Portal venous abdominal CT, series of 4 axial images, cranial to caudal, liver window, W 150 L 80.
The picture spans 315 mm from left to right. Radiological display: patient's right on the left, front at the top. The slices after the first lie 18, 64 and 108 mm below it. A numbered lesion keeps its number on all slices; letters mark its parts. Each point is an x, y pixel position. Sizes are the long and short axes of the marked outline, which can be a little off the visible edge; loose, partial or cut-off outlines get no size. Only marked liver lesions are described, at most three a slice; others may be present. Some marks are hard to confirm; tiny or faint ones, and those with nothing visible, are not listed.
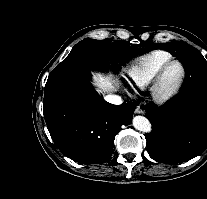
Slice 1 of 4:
(1) This slice shows a hypoattenuating lesion in the left hepatic lobe. This slice passes near its upper end. It measures about 85 HU against about 110 HU in the liver around it. It lies at (115, 82).
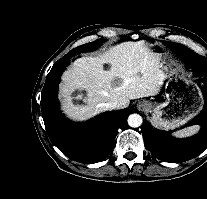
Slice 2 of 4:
Four marked liver lesions are seen on this slice. (2) 2.9 x 2.8 cm rounded hypoattenuating focal lesion mostly in the right hepatic lobe, at (79, 97). (1) 2.0 x 1.7 cm hypoattenuating lesion mostly in the left hepatic lobe, at (116, 82). (3) 1.4 x 1.3 cm rounded poorly enhancing, hypoattenuating lesion in the left hepatic lobe, at (107, 66). Lesion 2 is hypoattenuating to the liver parenchyma by about 50 HU (60 versus 110 HU).
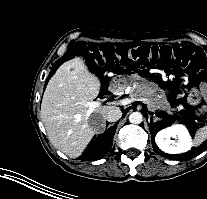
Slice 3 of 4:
Two marked liver lesions are seen on this slice. (4) 3.3 x 2.7 cm hypoattenuating mass lesion in the right hepatic lobe, at (96, 122). (5) Hypoattenuating lesion in the right hepatic lobe, anteriorly, at (71, 69). Lesion 4's attenuation is about 70 HU; the adjacent liver is about 110 HU.
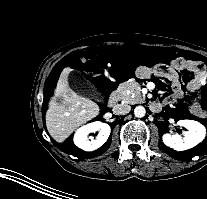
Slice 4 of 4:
(6) A rounded hypoattenuating lesion is seen in the right hepatic lobe. This slice passes near its upper end. It is hypoattenuating to the liver parenchyma by about 35 HU (70 versus 105 HU). Location on the image: (59, 100).
Summary: Seven marked liver lesions are seen on these slices in both lobes. The largest has a longest axial diameter of 33 mm over all slices, spans 30 mm from top to bottom and holds about 12 mL.